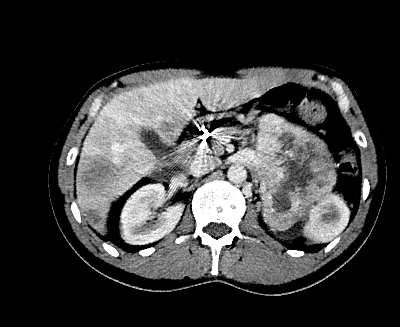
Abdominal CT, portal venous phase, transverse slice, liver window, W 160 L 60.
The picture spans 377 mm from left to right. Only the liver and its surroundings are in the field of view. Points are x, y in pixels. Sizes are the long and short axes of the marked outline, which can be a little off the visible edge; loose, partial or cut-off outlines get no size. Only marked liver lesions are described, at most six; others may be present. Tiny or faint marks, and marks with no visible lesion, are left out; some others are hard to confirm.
Three marked liver lesions are seen on this slice. (1) Rounded hypoattenuating lesion, 3.5 x 3.4 cm, in the right hepatic lobe, at (96, 171). (2) Hypoattenuating lesion, in the liver, at (169, 128). (3) 1.7 x 1.3 cm hypoattenuating focal lesion in the right lobe, at (92, 216). Lesion 1 measures about 65 HU against about 85 HU in the liver around it.